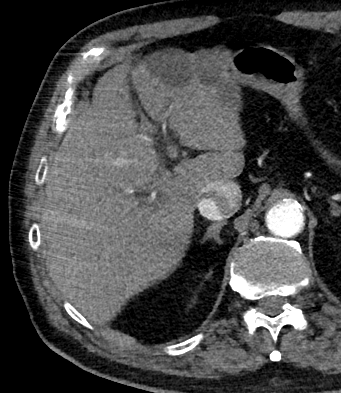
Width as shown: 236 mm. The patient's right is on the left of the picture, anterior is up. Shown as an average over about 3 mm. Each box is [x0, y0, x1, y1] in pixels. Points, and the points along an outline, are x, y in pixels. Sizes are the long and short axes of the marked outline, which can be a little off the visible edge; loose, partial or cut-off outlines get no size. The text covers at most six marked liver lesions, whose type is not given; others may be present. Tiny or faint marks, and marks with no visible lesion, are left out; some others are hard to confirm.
CT of the upper abdomen, axial image, soft-tissue window, W 360 L 60.
{"findings": "A hypoattenuating lesion is seen in the liver; it measures about 73 x 26 mm overall on this slice.", "appearance": "Its attenuation is about 10 HU; the adjacent liver is about 40 HU. It could be a cluster of lesions or two adjacent lesions that have merged.", "position": "172,51 180,51 194,62 196,55 201,51 213,53 219,60 218,74 232,82 237,89 236,105 232,108 223,105 219,100 218,87 201,81 195,74 185,86 170,86 143,69 142,59 146,54.", "impression": "Hypoattenuating lesion in the liver, 7.3 cm on this slice."}